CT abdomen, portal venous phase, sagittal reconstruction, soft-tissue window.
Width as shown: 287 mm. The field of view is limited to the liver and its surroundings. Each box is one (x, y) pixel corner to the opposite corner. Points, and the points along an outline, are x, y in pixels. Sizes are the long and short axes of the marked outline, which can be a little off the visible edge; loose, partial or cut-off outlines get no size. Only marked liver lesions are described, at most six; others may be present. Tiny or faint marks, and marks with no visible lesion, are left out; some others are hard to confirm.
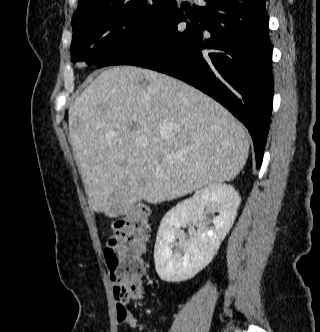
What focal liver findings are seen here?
This plane shows at least five marked liver lesions. (1) 14 by 12 mm hypoattenuating lesion in the liver, within (135, 74) to (149, 87). (2) Hypoattenuating lesion, in the liver, at (115, 206). (3) Hypoattenuating lesion in the liver, at (77, 123). (4) Hypoattenuating lesion, 9 mm, in the liver, within (96, 103) to (105, 111). (5) 9 mm hypoattenuating lesion in the liver, within (129, 122) to (138, 130).
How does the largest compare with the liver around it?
Lesion 1's attenuation is about 60 HU; the adjacent liver is about 100 HU.